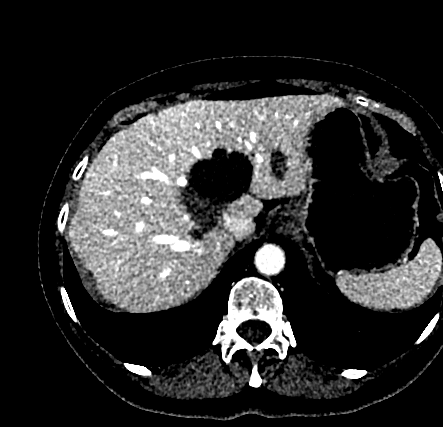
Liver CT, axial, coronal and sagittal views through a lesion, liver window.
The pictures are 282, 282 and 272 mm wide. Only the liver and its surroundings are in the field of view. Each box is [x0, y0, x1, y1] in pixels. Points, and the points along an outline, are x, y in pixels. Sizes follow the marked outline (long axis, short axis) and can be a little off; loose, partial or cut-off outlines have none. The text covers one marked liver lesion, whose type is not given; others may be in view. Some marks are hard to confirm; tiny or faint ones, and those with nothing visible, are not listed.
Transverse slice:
There is a hypoattenuating focal lesion in the left lobe, measuring about 18 by 12 mm. Its attenuation is about 50 HU; the adjacent liver is about 125 HU. It is well defined. Position: [269, 150, 287, 178].
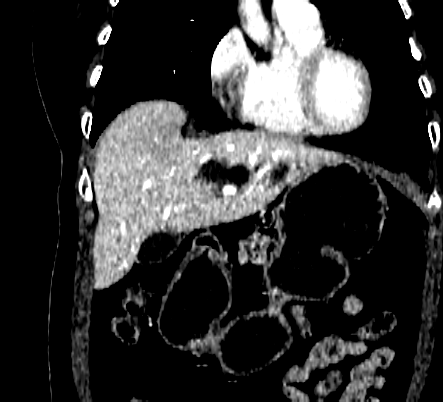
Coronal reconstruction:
16 by 11 mm. Its bounding box is [269, 163, 288, 184].
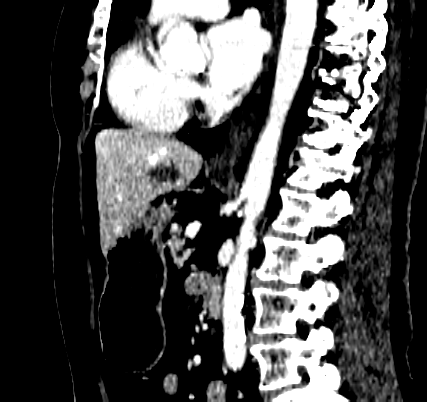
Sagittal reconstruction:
18 by 14 mm. Position: [150, 163, 178, 184].
Summary: The lesion spans 13 mm transverse, 18 mm anteroposterior and 14 mm craniocaudal, volume about 1.6 mL.